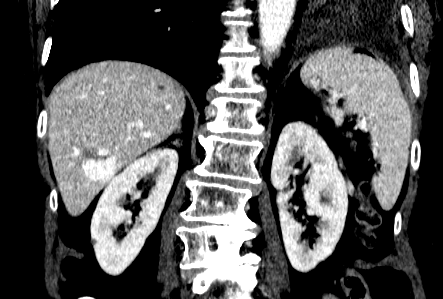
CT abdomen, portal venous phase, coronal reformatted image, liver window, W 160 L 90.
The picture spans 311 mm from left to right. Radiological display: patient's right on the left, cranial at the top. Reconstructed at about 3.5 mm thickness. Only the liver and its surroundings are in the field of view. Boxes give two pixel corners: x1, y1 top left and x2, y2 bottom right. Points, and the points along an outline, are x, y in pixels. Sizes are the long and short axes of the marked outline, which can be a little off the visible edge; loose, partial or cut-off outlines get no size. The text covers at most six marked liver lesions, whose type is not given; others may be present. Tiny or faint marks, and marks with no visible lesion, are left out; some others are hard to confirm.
On this image: Two marked liver lesions are seen on this plane. (1) Hyperattenuating focal lesion in the right liver lobe, at (103, 164). (2) Hypoattenuating focal lesion, 5 mm, in the right hepatic lobe, outline 158,85 163,85 163,89 158,89. At this size, lesion 2 is too small to characterize. Lesion 1's attenuation is about 160 HU; the adjacent liver is about 115 HU. It enhances unevenly.
Summary: Two liver lesions in the right lobe on this plane.